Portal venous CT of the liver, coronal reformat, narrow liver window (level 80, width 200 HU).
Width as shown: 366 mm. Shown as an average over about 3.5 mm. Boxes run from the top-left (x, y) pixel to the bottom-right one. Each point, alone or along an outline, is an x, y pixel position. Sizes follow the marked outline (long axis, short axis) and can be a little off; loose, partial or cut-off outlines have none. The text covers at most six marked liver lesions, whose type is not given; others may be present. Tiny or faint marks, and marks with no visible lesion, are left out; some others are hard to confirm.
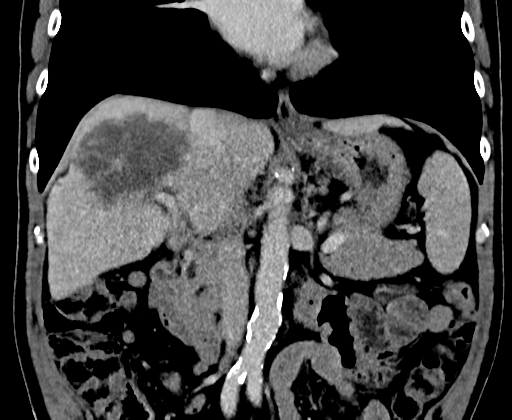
A poorly enhancing, hypoattenuating lesion is seen in the right hepatic lobe; it measures about 83 x 58 mm on this plane. It is hypoattenuating to the liver parenchyma by about 50 HU (50 versus 100 HU). It lies within (74, 115) to (187, 203).